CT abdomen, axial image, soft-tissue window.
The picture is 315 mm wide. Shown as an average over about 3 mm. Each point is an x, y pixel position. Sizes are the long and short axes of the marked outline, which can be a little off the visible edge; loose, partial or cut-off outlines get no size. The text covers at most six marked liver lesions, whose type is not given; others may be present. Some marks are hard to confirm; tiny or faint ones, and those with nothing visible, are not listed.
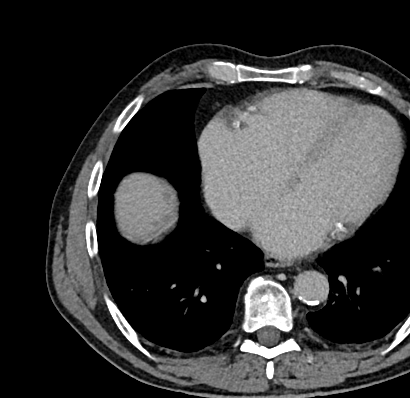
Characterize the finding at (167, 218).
Hypoattenuating lesion in the right lobe.
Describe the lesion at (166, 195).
Hypoattenuating focal lesion in the right hepatic lobe, about 3 mm. It is too small to characterize.